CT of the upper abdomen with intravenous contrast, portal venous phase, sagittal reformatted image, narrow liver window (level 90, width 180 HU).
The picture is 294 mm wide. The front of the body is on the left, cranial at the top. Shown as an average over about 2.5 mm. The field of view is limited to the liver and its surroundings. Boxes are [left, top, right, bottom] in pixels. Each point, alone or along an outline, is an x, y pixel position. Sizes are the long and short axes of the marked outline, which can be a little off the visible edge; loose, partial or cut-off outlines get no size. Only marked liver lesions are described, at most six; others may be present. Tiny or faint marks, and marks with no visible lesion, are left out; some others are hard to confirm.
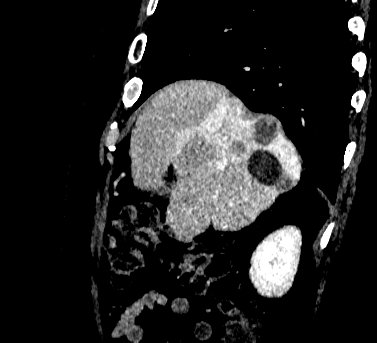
- Findings: There are four marked areas on this plane; they are parts of three liver lesions. (1a) Lobulated hypoattenuating part, 54 by 25 mm overall, in the right lobe, posteriorly, outline 262,117 271,118 277,124 274,138 270,143 265,146 265,148 277,158 281,167 281,180 276,184 272,185 263,184 262,182 257,180 251,174 248,167 251,154 253,151 261,147 254,139 253,132 255,122 257,119. (2) 30 by 24 mm hypoattenuating mass in the right liver lobe, outline 196,136 202,137 213,146 213,157 202,167 195,167 190,168 189,170 184,170 181,166 182,151 187,142. (3) 11 by 10 mm rounded hypoattenuating focal lesion in the right hepatic lobe, posteriorly, outline 236,141 242,142 245,148 244,152 238,154 233,152 232,145. (1b) Hypoattenuating part, in the right liver lobe, posteriorly, at (287, 182).
- Appearance: Part 1a's attenuation is about 35 HU; the adjacent liver is about 115 HU. It is partially enhancing, ranging from about 5 to 75 HU. Its outline is notched, as when neighboring lesions touch. It is well circumscribed.
- Impression: Multiple liver lesions in the right lobe, up to 5.4 cm here. All are hypoattenuating to the liver.